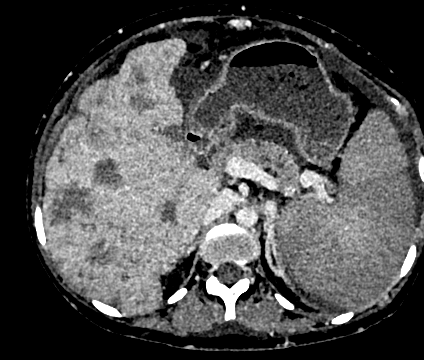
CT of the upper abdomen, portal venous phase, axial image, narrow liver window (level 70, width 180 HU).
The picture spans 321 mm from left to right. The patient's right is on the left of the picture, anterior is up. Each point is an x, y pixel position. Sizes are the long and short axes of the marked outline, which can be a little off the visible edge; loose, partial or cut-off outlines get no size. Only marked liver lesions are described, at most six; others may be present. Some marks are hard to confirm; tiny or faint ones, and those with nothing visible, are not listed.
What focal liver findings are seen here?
There are nine marked areas on this slice; they are parts of four liver lesions. (1a) Round hypoattenuating, poorly enhancing part, in the right liver lobe, at (72, 200). This slice passes near its lower end. (1b) Hypoattenuating part in the liver, at (141, 102). This slice passes near its lower end. (1c) Lobulated hypoattenuating part, in the right lobe, posteriorly, at (100, 254). It is larger on the slices above. (1d) Rounded poorly enhancing, hypoattenuating part in the right lobe, at (106, 173). It is larger on the slices above. (2) Oval hypoattenuating, poorly enhancing lesion, 19 by 14 mm, in the right lobe, at (168, 212). (3) Poorly enhancing, hypoattenuating focal lesion, 17 by 13 mm, in the liver, at (174, 132).
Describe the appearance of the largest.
Part 1a measures about 55 HU against about 95 HU in the liver around it.